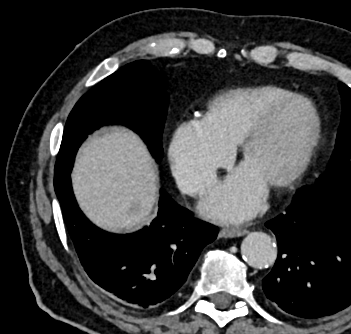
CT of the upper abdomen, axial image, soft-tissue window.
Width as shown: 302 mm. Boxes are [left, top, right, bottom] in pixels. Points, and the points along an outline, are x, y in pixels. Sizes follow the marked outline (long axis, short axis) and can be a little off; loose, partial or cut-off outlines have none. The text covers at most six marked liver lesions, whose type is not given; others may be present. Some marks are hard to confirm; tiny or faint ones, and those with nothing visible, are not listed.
Findings: A hypoattenuating lesion is seen in the right lobe; it measures about 14 by 11 mm on this slice. It is hypoattenuating to the liver parenchyma by about 25 HU (80 versus 105 HU). Location on the image: [127, 202, 140, 215].
Summary: Hypoattenuating lesion in the right lobe, up to 1.4 cm here.